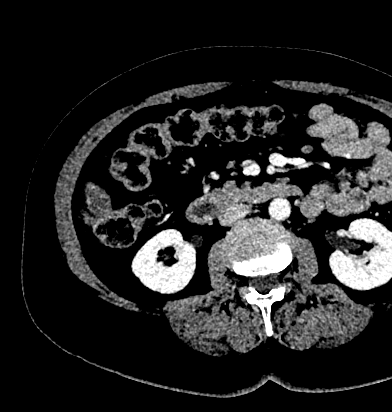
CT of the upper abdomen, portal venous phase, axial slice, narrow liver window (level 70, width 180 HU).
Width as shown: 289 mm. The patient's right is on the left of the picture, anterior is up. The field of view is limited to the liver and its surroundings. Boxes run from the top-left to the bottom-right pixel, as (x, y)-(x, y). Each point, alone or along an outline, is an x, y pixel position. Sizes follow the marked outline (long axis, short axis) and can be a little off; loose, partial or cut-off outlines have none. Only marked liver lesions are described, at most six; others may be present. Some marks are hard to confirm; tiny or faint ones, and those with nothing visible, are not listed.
Findings: A lesion is seen in the right lobe. It lies at (97, 201).
Impression: Lesion in the right lobe.